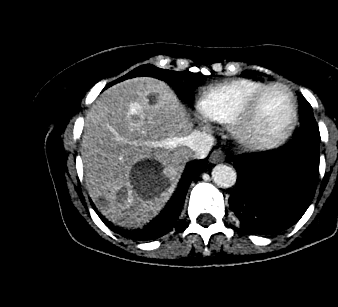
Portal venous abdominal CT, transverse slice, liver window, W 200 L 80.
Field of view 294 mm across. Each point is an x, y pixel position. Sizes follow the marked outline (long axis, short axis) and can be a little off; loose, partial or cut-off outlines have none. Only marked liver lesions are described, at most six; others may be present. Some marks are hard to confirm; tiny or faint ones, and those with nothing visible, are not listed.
Findings: This slice shows at least four marked liver lesions. (1) 38 by 37 mm hypoattenuating mass lesion mainly in the right lobe, at (148, 180). (2) Poorly enhancing, hypoattenuating focal lesion, 13 by 11 mm, in the right hepatic lobe, toward the back, at (121, 196). (3) Round hypoattenuating, poorly enhancing lesion, 12 by 10 mm, in the right liver lobe, posteriorly, abutting the liver capsule, at (101, 201). (4) 11 by 10 mm rounded poorly enhancing, hypoattenuating lesion in the liver, at (153, 98). Lesion 1 is hypoattenuating to the liver parenchyma by about 55 HU (30 versus 85 HU).
Summary: Multiple liver lesions, up to 3.8 cm here. All are hypoattenuating to the liver.